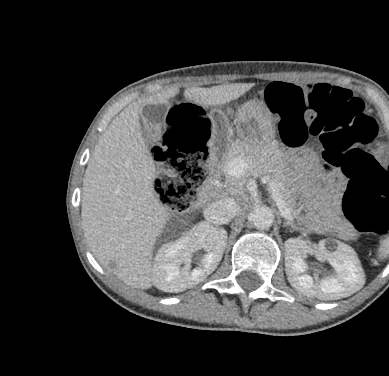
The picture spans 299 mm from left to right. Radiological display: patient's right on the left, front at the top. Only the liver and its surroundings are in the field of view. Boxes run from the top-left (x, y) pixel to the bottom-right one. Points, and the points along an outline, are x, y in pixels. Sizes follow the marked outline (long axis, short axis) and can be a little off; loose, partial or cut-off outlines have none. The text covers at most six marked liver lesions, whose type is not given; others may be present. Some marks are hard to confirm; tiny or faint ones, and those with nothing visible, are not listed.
CT abdomen, portal venous phase, transverse slice, abdominal window (level 40, width 400 HU).
This slice shows a hypoattenuating lesion in the right lobe, toward the back. It is larger on the slices above. It lies at (112, 264).